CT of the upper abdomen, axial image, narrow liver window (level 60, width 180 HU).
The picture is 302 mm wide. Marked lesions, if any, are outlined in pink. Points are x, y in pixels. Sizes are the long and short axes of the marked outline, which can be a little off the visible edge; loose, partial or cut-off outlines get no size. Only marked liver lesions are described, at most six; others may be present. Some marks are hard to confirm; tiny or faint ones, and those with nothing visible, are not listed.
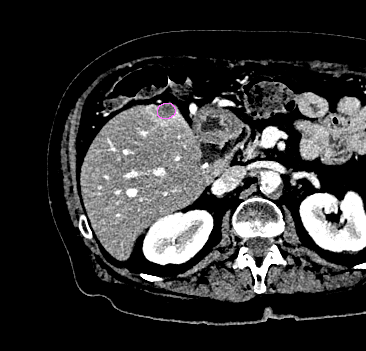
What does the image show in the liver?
Hypoattenuating lesion in the liver, subcapsular, about 14 by 12 mm.
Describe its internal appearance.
Its attenuation is about 45 HU; the adjacent liver is about 90 HU.